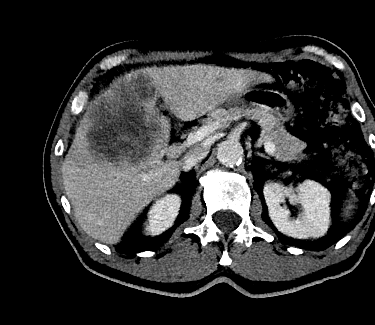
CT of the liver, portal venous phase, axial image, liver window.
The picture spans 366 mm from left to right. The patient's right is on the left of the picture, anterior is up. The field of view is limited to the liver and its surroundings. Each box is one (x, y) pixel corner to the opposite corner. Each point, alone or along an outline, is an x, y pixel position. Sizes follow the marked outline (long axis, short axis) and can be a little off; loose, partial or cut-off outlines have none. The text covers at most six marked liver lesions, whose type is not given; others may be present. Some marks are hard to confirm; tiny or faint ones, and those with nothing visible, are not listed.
{"findings": "This slice shows a hypoattenuating, poorly enhancing mass mainly in the right lobe, about 9.6 x 7.6 cm.", "appearance": "Its attenuation is about 45 HU; the adjacent liver is about 85 HU.", "position": "Its edge follows 136,74 145,75 155,90 155,96 147,100 143,106 149,115 158,119 162,137 145,160 136,165 128,164 118,167 108,161 97,160 91,154 86,136 89,128 87,114 90,106 108,95 119,81.", "impression": "Hypoattenuating, poorly enhancing mass mainly in the right lobe, 9.6 cm on this slice."}